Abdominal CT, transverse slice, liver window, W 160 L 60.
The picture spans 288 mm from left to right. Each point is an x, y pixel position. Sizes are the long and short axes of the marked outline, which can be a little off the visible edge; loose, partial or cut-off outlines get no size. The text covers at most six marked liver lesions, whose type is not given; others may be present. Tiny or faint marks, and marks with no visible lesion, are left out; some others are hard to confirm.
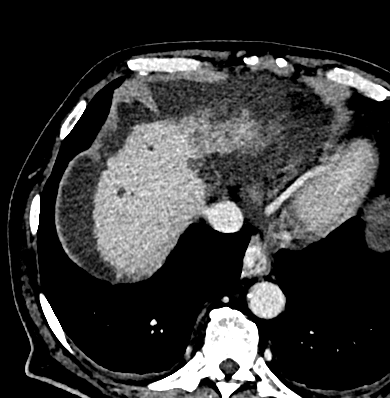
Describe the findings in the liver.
This slice shows at least three marked liver lesions. (1) Hypoattenuating lesion in the left hepatic lobe, at (192, 163). (2) Hypoattenuating lesion, 7 mm, in the right liver lobe, at (121, 191). (3) 4 mm hypoattenuating focal lesion in the liver, at (150, 148). Lesions 2 and 3 are too small to characterize.